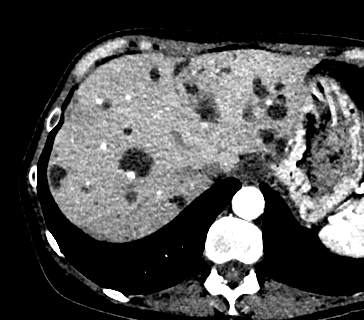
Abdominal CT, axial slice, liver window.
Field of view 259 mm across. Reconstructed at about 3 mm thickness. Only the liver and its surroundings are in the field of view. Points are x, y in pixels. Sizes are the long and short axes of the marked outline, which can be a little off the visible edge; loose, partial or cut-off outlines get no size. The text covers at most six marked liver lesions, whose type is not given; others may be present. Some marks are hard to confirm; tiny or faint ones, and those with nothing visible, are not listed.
- Findings: There are at least 12 marked areas on this slice; they are parts of at least 11 liver lesions. (1) Hypoattenuating lesion, in the left hepatic lobe, at (269, 108). (2a) Rounded hypoattenuating part in the right hepatic lobe, at (136, 161). This slice passes near its upper end. (3) Hypoattenuating lesion, in the left hepatic lobe, at (271, 137). (4) Hypoattenuating lesion, 17 x 13 mm, in the right hepatic lobe, at (56, 174). (5) Hypoattenuating focal lesion, in the left hepatic lobe, at (209, 115). This slice passes near its upper end. (2b) Hypoattenuating part, in the right liver lobe, at (130, 195). This slice passes near its upper end.
- Impression: Multiple liver lesions in both lobes. All are hypoattenuating to the liver.